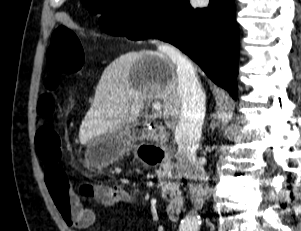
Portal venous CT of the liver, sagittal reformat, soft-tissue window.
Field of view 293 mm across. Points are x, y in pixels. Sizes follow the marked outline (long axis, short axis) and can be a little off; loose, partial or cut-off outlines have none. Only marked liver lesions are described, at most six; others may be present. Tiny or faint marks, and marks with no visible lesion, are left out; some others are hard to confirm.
Description: Hypoattenuating lesion in the left lobe, about 4.6 x 4.2 cm. It is hypoattenuating to the liver parenchyma by about 75 HU (35 versus 110 HU). It enhances only in part, measuring from about 10 to 80 HU.
Conclusion: Hypoattenuating lesion in the left lobe, 4.6 cm on this plane.